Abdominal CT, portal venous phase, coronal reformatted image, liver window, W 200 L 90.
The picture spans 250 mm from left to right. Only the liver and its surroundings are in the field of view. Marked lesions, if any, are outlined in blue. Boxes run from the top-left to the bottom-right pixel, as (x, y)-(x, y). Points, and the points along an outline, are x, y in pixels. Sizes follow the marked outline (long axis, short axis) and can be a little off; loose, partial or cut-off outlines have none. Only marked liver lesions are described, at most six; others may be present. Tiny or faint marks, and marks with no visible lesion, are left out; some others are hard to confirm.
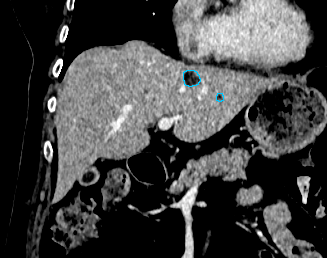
FINDINGS: Two marked liver lesions are seen on this plane. (1) 13 by 12 mm round hypoattenuating lesion in the left lobe, at (191, 78). (2) 5 mm hypoattenuating lesion in the left lobe, at (219, 97). At this size, lesion 2 is too small to characterize. Lesion 1 measures about 20 HU against about 105 HU in the liver around it. Its margin is well defined.
Impression: Two liver lesions in the left lobe, the largest 1.3 cm on this plane.